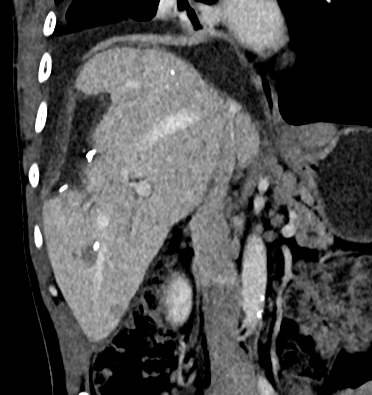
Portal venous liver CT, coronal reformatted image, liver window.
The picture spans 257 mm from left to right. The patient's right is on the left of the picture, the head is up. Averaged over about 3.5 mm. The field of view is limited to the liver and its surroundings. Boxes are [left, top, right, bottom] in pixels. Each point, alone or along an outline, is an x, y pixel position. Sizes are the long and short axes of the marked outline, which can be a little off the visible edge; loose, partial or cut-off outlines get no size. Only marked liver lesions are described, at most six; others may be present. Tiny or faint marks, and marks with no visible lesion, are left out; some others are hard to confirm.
{"findings": "A rounded hypoattenuating lesion is seen in the right lobe; it measures about 14 x 12 mm on this plane.", "appearance": "It measures about 75 HU against about 110 HU in the liver around it.", "position": "[81, 246, 97, 264].", "impression": "Rounded hypoattenuating lesion in the right lobe, 1.4 cm on this plane."}